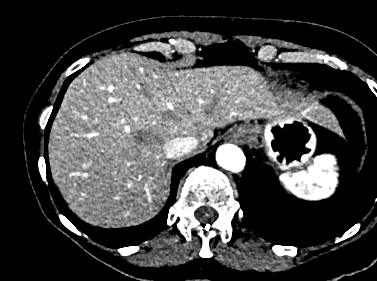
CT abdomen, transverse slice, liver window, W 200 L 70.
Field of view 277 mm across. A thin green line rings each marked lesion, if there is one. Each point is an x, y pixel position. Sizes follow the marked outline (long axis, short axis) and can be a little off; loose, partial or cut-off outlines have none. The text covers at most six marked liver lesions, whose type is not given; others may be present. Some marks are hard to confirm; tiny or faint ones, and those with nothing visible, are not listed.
No liver lesion is outlined on this slice.